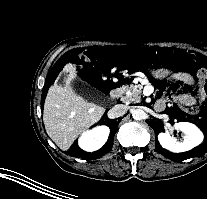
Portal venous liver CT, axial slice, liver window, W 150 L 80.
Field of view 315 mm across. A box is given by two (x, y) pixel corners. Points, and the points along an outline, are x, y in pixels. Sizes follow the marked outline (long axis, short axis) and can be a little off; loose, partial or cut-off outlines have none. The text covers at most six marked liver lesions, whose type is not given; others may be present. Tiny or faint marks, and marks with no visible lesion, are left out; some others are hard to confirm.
On this image: A hypoattenuating lesion is seen in the right liver lobe; it measures about 24 by 17 mm on this slice. It is hypoattenuating to the liver parenchyma by about 50 HU (65 versus 115 HU). Outline: (61, 72) (66, 72) (68, 73) (68, 78) (64, 86) (61, 86) (57, 84) (57, 78) (59, 74).
Conclusion: Hypoattenuating lesion in the right liver lobe, up to 2.4 cm here.